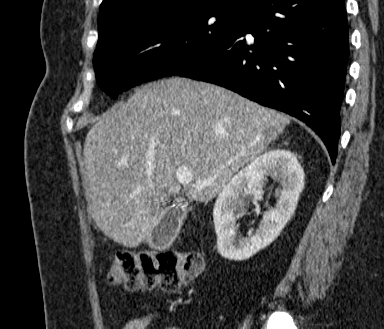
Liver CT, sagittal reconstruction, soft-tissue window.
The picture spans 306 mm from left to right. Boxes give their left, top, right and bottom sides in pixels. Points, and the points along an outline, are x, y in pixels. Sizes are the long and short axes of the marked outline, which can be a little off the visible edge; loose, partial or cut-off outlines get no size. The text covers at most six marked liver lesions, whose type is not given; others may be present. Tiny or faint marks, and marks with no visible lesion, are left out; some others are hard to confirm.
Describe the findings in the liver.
There is a rounded hypoattenuating focal lesion in the right hepatic lobe, posteriorly, measuring about 10 by 10 mm.
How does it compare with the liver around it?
Its attenuation is about 40 HU; the adjacent liver is about 80 HU.
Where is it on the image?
Outline: (267, 127) (273, 127) (275, 129) (275, 133) (272, 137) (266, 137) (264, 135) (264, 129).